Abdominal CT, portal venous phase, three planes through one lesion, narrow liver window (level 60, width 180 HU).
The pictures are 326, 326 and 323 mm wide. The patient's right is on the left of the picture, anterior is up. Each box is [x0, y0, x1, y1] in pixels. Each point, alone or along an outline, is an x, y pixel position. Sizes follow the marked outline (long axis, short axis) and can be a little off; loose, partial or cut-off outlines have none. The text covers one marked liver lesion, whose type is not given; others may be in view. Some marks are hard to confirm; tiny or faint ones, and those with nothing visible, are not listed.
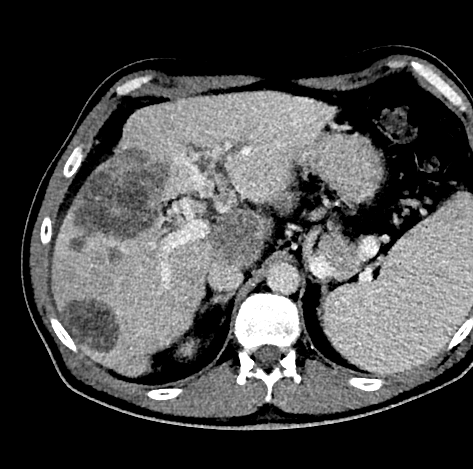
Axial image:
Oval hypoattenuating mass in the right lobe, about 45 x 32 mm. It is hypoattenuating to the liver parenchyma by about 50 HU (30 versus 80 HU). Location on the image: [61, 299, 118, 351].
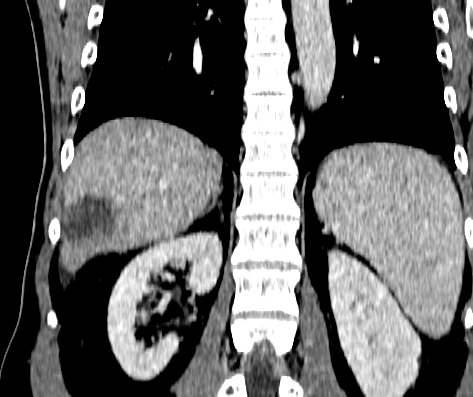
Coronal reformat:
40 x 35 mm. Location on the image: [63, 194, 116, 246].
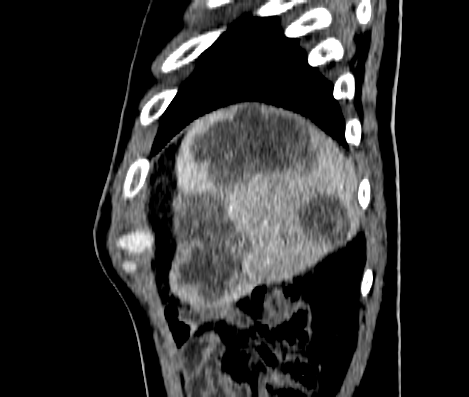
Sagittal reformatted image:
38 x 36 mm. Position: [298, 194, 349, 246].
Impression: The lesion spans 40 mm transverse, 38 mm anteroposterior and 36 mm craniocaudal, volume about 26 mL.